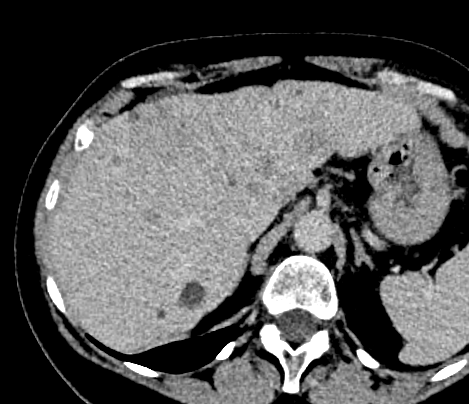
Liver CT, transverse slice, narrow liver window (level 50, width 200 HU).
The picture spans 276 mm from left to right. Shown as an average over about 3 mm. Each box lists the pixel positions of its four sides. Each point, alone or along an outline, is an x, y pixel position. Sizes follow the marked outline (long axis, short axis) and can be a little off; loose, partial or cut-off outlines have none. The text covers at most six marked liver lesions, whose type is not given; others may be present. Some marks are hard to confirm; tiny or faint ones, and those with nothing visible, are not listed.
There are at least six marked areas on this slice; they are parts of at least five liver lesions. (1) Slightly hypoattenuating focal lesion, in the left liver lobe, at (312, 140). It is larger on the slices below. (2) 1.6 x 1.4 cm round hypoattenuating lesion in the right lobe, toward the back, outline (191, 282) (198, 283) (203, 287) (205, 295) (200, 304) (188, 307) (180, 301) (180, 296) (186, 284). (3a) Hypoattenuating part in the liver, at (161, 113). It is larger on the slices below. (4) 0.8 x 0.6 cm hypoattenuating lesion in the liver, outline (266, 160) (270, 161) (272, 167) (269, 173) (265, 173) (262, 169) (263, 163). (3b) Hypoattenuating part in the right hepatic lobe, anteriorly, at (135, 117). It is larger on the slices below. (5) Hypoattenuating lesion, 0.5 cm, in the right lobe, posteriorly, within left=157, top=310, right=165, bottom=317. Lesions 4 and 5 are too small to characterize. Lesion 1 measures about 65 HU against about 80 HU in the liver around it.